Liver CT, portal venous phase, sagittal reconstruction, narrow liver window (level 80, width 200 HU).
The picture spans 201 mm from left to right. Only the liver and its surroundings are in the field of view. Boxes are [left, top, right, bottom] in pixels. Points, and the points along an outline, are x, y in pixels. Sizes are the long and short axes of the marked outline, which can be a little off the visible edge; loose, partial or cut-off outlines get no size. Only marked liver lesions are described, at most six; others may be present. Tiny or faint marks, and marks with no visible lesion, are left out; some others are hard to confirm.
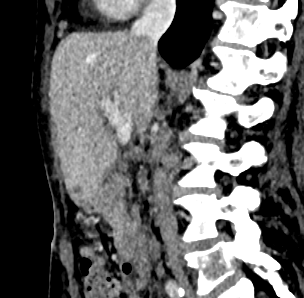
FINDINGS: This plane shows a hypoattenuating focal lesion in the left liver lobe, about 0.7 cm. At this size it is too small to characterize. Location on the image: [71, 186, 81, 193].
Conclusion: Hypoattenuating focal lesion in the left liver lobe, 7 mm on this plane.